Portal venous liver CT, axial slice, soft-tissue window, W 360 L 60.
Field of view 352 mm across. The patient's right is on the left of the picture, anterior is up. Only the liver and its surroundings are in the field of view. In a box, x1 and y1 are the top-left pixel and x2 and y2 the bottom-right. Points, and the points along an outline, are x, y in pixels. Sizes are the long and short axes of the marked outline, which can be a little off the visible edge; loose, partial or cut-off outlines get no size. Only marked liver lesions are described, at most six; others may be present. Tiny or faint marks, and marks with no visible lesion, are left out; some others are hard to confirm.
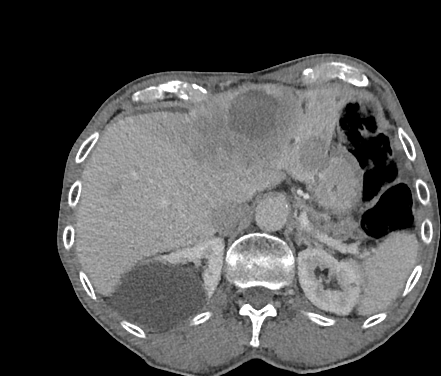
On this image: This slice shows three marked liver lesions. (1) 8.7 x 5.8 cm poorly enhancing, hypoattenuating mass mostly in the left hepatic lobe, within x1=191 y1=88 x2=292 y2=171. (2) 2.9 x 2.2 cm oval hypoattenuating lesion in the left hepatic lobe, within x1=300 y1=137 x2=327 y2=169. (3) Hypoattenuating lesion, 1.2 x 1.0 cm, in the right liver lobe, within x1=108 y1=181 x2=120 y2=193. Lesion 1 is hypoattenuating to the liver parenchyma by about 30 HU (55 versus 85 HU).
Impression: Three liver lesions in both lobes, the largest 8.7 cm on this slice. All are hypoattenuating to the liver.